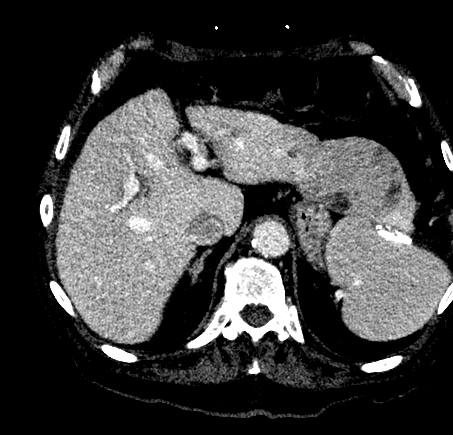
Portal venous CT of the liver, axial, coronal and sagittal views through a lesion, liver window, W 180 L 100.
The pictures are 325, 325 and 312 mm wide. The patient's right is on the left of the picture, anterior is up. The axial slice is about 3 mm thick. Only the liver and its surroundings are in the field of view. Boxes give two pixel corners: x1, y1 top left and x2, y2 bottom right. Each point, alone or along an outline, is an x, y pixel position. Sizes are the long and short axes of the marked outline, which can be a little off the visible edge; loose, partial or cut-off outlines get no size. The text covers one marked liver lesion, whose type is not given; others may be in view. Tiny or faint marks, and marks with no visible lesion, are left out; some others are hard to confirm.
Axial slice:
Large lesion with heterogeneous enhancement mostly in the left hepatic lobe, subcapsular. Its values run from about 60 to 125 HU. Location on the image: (365, 180).
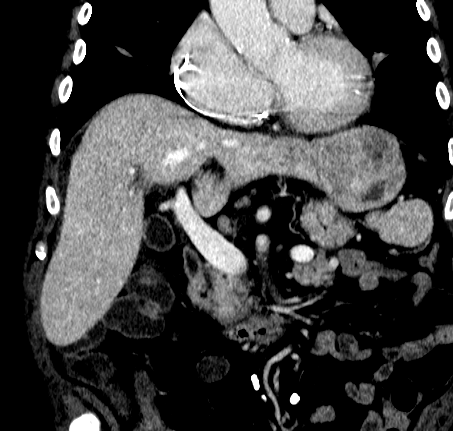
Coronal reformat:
66 by 62 mm. It lies within x1=323 y1=127 x2=405 y2=205.
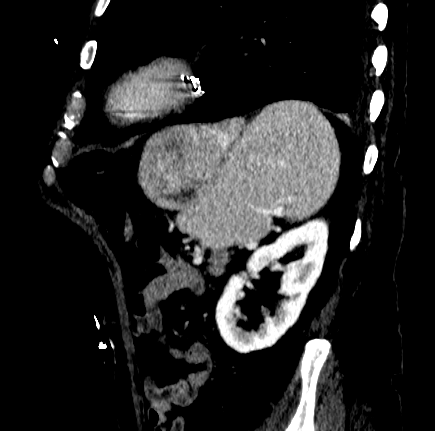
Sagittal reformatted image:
66 by 56 mm. Location on the image: x1=139 y1=127 x2=223 y2=205.
Summary: Large lesion with heterogeneous enhancement mostly in the left hepatic lobe.